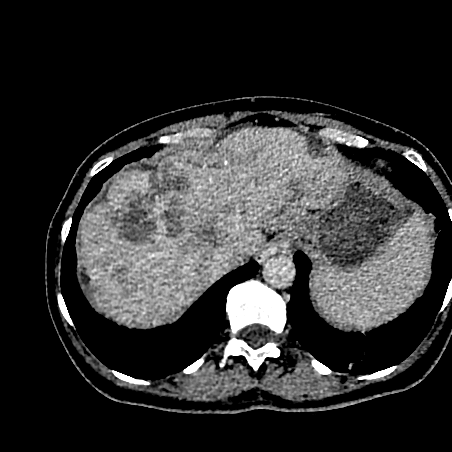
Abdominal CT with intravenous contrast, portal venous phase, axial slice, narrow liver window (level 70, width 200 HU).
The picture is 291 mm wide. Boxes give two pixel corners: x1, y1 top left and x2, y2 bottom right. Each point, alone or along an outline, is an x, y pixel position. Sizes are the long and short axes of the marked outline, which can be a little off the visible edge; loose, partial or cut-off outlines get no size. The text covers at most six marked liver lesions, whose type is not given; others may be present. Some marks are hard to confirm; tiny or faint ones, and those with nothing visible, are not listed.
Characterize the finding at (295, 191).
Hypoattenuating focal lesion in the left lobe. It is larger on the slices below. It measures about 60 HU against about 85 HU in the liver around it.
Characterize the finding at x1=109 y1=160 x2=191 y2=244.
Hypoattenuating mass mainly in the right lobe, about 60 x 42 mm. Its attenuation is about 60 HU; the adjacent liver is about 90 HU. It is partially enhancing, ranging from about 25 to 100 HU.
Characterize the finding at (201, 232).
Hypoattenuating lesion in the liver.